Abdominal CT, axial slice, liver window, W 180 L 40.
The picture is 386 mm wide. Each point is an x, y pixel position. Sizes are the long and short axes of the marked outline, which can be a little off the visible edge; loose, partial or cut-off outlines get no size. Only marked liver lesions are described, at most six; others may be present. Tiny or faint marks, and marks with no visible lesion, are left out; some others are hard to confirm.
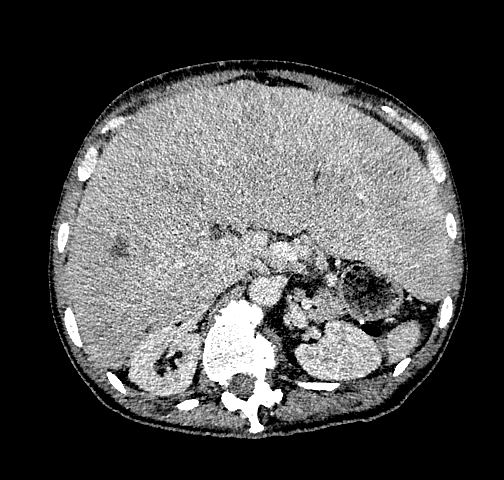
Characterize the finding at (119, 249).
Round hypoattenuating lesion in the right liver lobe, about 2.0 x 1.7 cm. Its attenuation is about 30 HU; the adjacent liver is about 65 HU.
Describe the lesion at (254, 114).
Lobulated mildly hypoattenuating lesion in the left liver lobe. It is hypoattenuating to the liver parenchyma by about 10 HU (65 versus 75 HU). Its outline is notched, as when neighboring lesions touch.